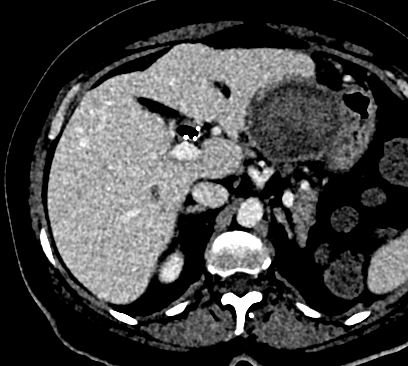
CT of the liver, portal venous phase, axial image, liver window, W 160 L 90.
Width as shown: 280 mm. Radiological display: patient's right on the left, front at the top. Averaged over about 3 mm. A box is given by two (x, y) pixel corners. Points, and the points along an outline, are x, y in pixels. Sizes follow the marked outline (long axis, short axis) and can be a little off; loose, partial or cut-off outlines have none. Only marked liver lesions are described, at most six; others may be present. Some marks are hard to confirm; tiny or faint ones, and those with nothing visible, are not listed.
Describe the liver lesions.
Two focal liver lesions are marked on this slice. (1) Ovoid hypoattenuating, poorly enhancing lesion, 74 x 56 mm, mainly in the left lobe, outline (296, 76) (311, 80) (319, 87) (337, 98) (340, 107) (340, 127) (335, 138) (320, 151) (302, 157) (275, 157) (265, 152) (259, 144) (253, 140) (241, 142) (239, 140) (239, 133) (245, 129) (245, 117) (253, 97) (260, 90) (276, 84) (284, 79). (2) Ovoid hypoattenuating lesion, 10 x 6 mm, in the right hepatic lobe, outline (153, 186) (157, 186) (158, 188) (158, 199) (153, 199) (151, 196) (150, 191).
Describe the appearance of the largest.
Lesion 1's attenuation is about 50 HU; the adjacent liver is about 110 HU.